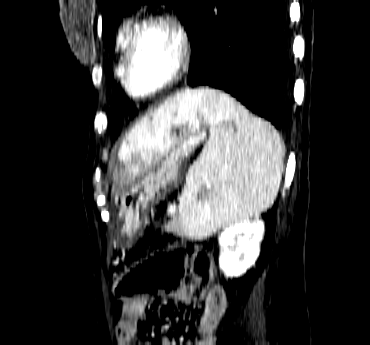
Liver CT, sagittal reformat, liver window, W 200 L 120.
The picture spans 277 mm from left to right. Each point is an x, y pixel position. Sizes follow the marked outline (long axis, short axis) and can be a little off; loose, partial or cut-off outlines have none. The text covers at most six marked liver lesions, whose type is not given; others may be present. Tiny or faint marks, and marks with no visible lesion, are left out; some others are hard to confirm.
Two focal liver lesions are marked on this plane. (1) Lesion, 13 x 10 mm, in the left lobe, at (180, 129). (2) 7 mm hyperattenuating lesion in the left liver lobe, at (124, 151).